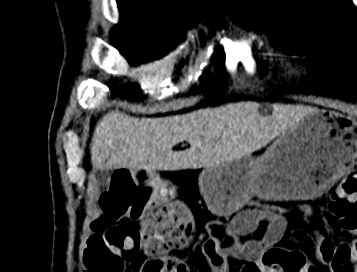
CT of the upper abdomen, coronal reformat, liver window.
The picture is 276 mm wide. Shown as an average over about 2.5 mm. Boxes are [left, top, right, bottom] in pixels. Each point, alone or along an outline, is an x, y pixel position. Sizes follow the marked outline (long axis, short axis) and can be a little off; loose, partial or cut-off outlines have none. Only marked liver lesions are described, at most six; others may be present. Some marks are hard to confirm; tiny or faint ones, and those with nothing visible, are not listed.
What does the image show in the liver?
A hypoattenuating lesion is seen in the left liver lobe, subcapsular; it measures about 12 by 11 mm on this plane.
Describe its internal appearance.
Its attenuation is about 5 HU; the adjacent liver is about 65 HU. Its margin is well defined.
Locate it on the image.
Its bounding box is [258, 103, 272, 115].